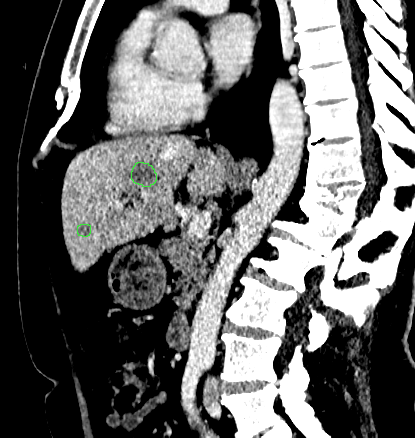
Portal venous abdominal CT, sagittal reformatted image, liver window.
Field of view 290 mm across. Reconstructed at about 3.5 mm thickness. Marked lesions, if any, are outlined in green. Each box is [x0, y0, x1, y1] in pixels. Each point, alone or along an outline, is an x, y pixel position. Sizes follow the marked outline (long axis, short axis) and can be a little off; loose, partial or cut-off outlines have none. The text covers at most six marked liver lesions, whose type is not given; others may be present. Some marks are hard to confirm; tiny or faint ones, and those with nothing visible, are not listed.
Description: This plane shows two marked liver lesions. (1) 18 x 16 mm hypoattenuating focal lesion in the left hepatic lobe, at (143, 174). (2) 9 mm hypoattenuating lesion in the left lobe, at (84, 230). Lesion 1 measures about 60 HU against about 95 HU in the liver around it.
Summary: Two liver lesions in the left lobe, the largest 1.8 cm on this plane.